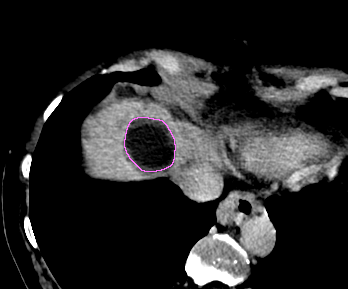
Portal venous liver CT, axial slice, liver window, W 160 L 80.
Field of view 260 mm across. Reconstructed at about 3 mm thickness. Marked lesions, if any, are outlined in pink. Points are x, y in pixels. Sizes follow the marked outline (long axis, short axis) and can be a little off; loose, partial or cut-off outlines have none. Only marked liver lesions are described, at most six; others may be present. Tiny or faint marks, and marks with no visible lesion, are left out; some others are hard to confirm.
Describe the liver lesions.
A hypoattenuating focal lesion is seen in the liver; it measures about 44 x 36 mm on this slice.
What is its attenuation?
It measures about 10 HU against about 95 HU in the liver around it.